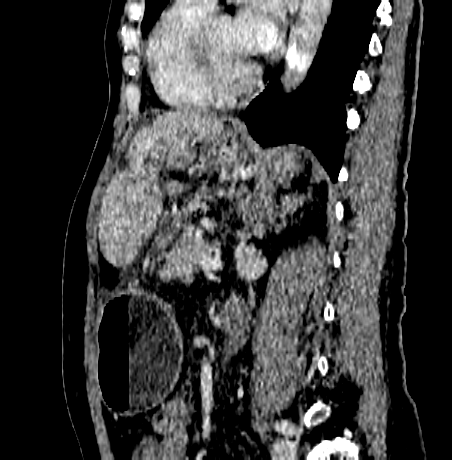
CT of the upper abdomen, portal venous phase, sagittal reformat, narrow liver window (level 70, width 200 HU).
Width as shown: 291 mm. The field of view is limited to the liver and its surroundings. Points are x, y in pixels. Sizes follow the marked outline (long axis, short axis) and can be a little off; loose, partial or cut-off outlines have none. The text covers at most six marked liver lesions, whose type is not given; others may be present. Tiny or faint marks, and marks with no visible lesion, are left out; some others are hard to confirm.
A hypoattenuating lesion is seen in the left hepatic lobe. Its attenuation is about 70 HU; the adjacent liver is about 90 HU. It enhances unevenly, from about 40 to 100 HU. It could be a cluster of lesions or two adjacent lesions that have merged. Location on the image: (182, 155).